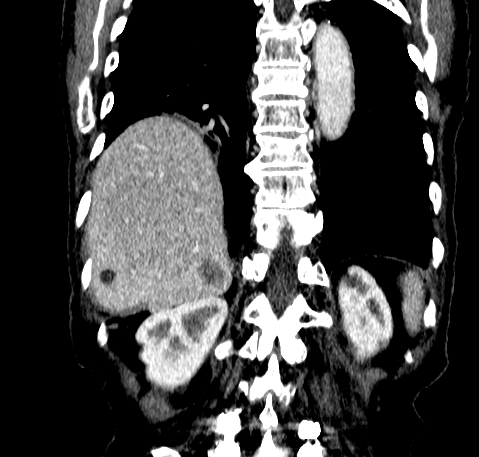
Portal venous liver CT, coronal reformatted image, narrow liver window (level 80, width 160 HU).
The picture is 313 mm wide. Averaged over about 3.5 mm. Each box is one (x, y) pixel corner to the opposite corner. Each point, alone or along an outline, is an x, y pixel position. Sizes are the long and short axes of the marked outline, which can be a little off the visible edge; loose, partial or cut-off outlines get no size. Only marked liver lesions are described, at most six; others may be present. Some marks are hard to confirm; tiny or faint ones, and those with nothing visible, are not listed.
- Findings: Two marked liver lesions are seen on this plane. (1) Hypoattenuating focal lesion, in the right lobe, at (212, 273). Only its margin lies in this plane. (2) 1.1 x 1.0 cm hypoattenuating lesion in the right liver lobe, outline 104,269 111,269 114,272 115,276 112,282 104,283 100,280 100,272.
- Appearance: Lesion 1's attenuation is about 65 HU; the adjacent liver is about 105 HU.
- Impression: Multiple liver lesions in the right lobe.